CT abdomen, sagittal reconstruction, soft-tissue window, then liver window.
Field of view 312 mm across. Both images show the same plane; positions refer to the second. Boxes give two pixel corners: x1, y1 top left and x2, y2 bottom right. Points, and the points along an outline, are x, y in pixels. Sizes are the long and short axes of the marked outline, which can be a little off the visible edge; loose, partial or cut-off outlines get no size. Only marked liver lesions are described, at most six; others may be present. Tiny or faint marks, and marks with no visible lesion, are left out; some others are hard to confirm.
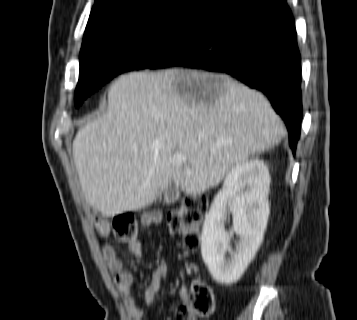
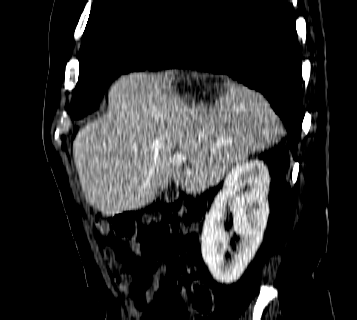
Description: There is a hypoattenuating mass lesion in the right hepatic lobe, abutting the liver capsule, measuring about 48 by 34 mm. It is hypoattenuating to the liver parenchyma by about 60 HU (45 versus 105 HU). Location on the image: x1=171 y1=69 x2=225 y2=108.
Summary: Hypoattenuating mass lesion in the right hepatic lobe, up to 4.8 cm here.